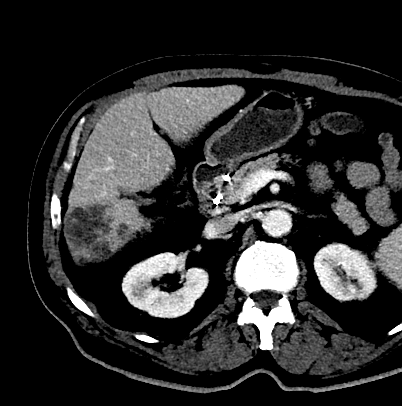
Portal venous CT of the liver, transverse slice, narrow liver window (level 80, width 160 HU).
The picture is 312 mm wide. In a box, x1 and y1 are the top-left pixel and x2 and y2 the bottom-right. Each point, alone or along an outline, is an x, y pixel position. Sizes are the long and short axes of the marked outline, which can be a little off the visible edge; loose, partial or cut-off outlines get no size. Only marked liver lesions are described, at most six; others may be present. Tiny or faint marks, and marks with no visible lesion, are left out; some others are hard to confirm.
Findings: There is a hypoattenuating, poorly enhancing mass lesion in the right liver lobe, subcapsular, measuring about 52 by 48 mm. It measures about 45 HU against about 90 HU in the liver around it. Its outline runs through 95,203 108,206 107,214 111,219 111,225 113,227 125,224 131,229 131,233 126,239 115,243 112,253 107,258 80,264 76,259 76,253 71,248 65,233 66,219 73,208 84,207.
IMPRESSION: Hypoattenuating, poorly enhancing mass lesion in the right liver lobe, up to 5.2 cm here.